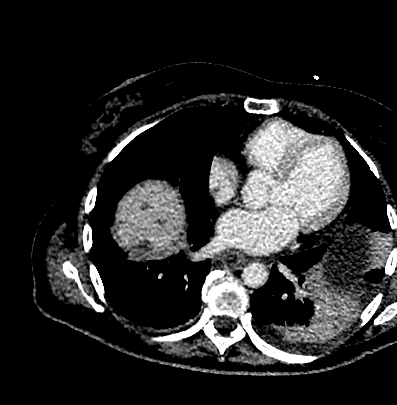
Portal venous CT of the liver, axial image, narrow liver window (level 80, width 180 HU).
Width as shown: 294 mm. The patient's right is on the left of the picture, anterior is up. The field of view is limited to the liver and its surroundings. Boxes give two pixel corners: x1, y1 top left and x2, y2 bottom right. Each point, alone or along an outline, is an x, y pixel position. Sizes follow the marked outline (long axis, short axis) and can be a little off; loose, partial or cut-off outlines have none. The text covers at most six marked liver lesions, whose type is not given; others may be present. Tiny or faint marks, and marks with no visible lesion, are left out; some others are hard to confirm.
Findings: This slice shows two marked liver lesions. (1) 17 x 14 mm poorly enhancing, hypoattenuating lesion in the right liver lobe, within x1=131 y1=240 x2=153 y2=257. (2) Hypoattenuating focal lesion, 6 mm, in the liver, within x1=141 y1=203 x2=149 y2=209. Lesion 2 is too small to characterize. Lesion 1's attenuation is about 45 HU; the adjacent liver is about 90 HU.
Conclusion: Two liver lesions, the largest 1.7 cm on this slice.